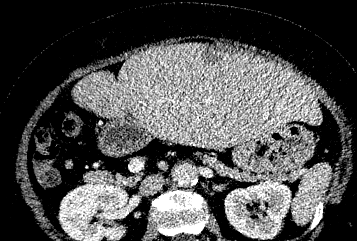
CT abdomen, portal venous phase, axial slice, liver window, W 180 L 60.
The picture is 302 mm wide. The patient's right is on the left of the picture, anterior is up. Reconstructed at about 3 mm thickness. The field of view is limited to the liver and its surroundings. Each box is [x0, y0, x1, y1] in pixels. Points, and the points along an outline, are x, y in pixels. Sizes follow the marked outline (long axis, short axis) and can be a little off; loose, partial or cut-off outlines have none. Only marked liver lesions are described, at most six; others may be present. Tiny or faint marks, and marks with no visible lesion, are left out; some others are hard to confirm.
FINDINGS: A rounded poorly enhancing, hypoattenuating lesion is seen in the liver; it measures about 19 x 16 mm on this slice. It is hypoattenuating to the liver parenchyma by about 30 HU (60 versus 90 HU). Its edge follows 207,45 215,46 218,49 222,57 219,62 212,64 204,61 202,58 202,51 203,48.
Conclusion: Rounded poorly enhancing, hypoattenuating lesion in the liver, up to 1.9 cm here.